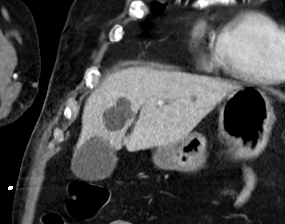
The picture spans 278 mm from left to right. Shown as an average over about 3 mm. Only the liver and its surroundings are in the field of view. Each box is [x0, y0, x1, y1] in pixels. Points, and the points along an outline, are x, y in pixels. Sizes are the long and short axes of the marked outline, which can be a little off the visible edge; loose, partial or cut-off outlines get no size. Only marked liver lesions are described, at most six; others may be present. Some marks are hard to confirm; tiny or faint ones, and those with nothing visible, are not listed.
Liver CT, coronal reformatted image, abdominal window (level 50, width 350 HU).
Two focal liver lesions are marked on this plane. (1) Hypoattenuating focal lesion, 36 x 25 mm, in the right lobe, within [103, 97, 133, 130]. (2) Hypoattenuating focal lesion, 7 mm, in the left hepatic lobe, within [191, 95, 196, 101]. At this size, lesion 2 is too small to characterize. Lesion 1 is hypoattenuating to the liver parenchyma by about 100 HU (10 versus 110 HU). It is well defined.